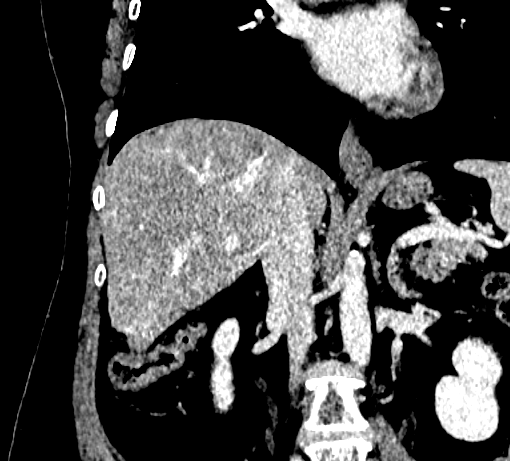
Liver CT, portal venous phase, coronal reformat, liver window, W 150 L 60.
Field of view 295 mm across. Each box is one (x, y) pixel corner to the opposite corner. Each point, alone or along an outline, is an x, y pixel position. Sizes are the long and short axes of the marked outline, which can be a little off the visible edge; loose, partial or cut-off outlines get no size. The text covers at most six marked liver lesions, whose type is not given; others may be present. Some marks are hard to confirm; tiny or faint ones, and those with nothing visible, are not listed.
FINDINGS: This plane shows a round hypoattenuating lesion in the liver, about 13 by 12 mm. It is hypoattenuating to the liver parenchyma by about 20 HU (55 versus 75 HU). Outline: 254,135 260,138 262,151 259,155 246,155 243,151 243,145 248,138.
Conclusion: Round hypoattenuating lesion in the liver, up to 1.3 cm here.